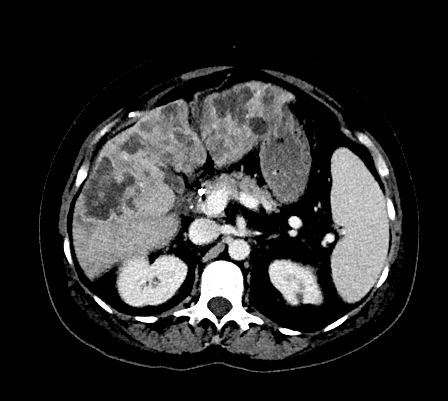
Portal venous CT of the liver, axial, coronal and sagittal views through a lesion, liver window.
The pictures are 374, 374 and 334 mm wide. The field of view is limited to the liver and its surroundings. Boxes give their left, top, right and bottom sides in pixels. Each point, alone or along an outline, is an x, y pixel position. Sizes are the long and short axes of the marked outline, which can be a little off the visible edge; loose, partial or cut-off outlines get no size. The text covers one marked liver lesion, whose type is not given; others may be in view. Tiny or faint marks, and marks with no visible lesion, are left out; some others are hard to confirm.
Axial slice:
This slice shows a hypoattenuating mass lesion in the right hepatic lobe, about 5.4 x 5.0 cm. It is hypoattenuating to the liver parenchyma by about 45 HU (30 versus 75 HU). It is partially enhancing, ranging from about 10 to 70 HU. Location on the image: left=82, top=157, right=140, bottom=219.
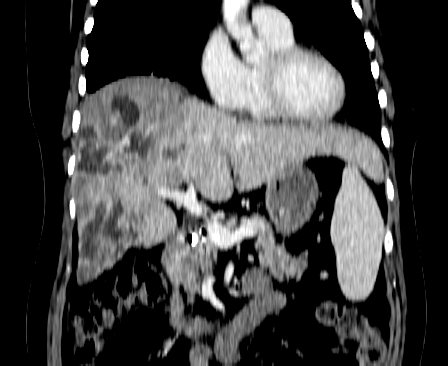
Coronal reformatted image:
Position: (111, 228).
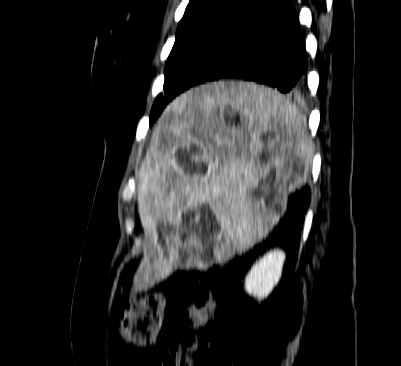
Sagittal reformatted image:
5.9 x 5.4 cm. Position: left=157, top=201, right=219, bottom=266.
Impression: Hypoattenuating mass lesion in the right hepatic lobe.